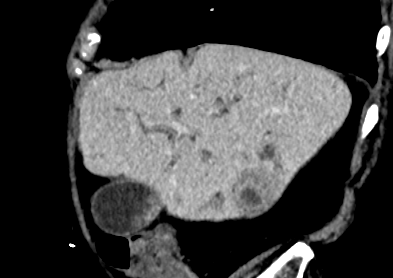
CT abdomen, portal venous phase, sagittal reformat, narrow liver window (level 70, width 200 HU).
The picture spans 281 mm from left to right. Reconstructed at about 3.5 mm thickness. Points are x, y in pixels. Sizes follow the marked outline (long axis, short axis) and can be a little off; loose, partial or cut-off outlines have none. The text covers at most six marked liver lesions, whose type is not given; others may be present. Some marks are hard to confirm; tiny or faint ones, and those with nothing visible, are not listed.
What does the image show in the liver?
A lobulated hypoattenuating mass is seen in the right hepatic lobe.
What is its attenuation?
It measures about 70 HU against about 100 HU in the liver around it. It is partially enhancing, ranging from about 35 to 95 HU. Its outline is notched, as when neighboring lesions touch.
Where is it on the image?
Location on the image: (252, 192).